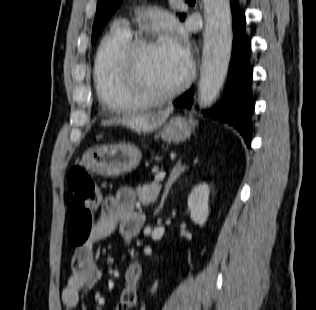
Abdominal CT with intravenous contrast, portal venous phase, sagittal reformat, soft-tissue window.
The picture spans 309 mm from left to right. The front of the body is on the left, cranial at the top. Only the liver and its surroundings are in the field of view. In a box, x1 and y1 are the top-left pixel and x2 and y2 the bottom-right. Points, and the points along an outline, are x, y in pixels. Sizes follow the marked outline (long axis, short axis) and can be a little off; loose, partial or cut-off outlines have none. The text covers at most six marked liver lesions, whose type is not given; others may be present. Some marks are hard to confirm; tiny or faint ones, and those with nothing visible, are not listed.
FINDINGS: This plane shows a hypoattenuating lesion in the left liver lobe. It is hypoattenuating to the liver parenchyma by about 30 HU (45 versus 75 HU). It lies at (153, 116).
IMPRESSION: Hypoattenuating lesion in the left liver lobe.